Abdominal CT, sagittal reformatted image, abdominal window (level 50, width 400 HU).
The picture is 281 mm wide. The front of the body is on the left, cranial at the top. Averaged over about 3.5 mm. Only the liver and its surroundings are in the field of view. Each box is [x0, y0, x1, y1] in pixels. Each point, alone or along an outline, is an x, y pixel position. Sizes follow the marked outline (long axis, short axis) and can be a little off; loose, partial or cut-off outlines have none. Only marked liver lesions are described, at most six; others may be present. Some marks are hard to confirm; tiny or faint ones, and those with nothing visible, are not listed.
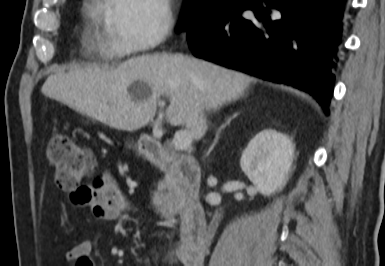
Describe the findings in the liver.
There is a rounded hypoattenuating lesion in the liver, measuring about 19 by 18 mm.
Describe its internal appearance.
It is hypoattenuating to the liver parenchyma by about 80 HU (5 versus 85 HU). Its margin is well defined.
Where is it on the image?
Its outline runs through 135,79 142,79 150,86 150,98 145,100 144,102 134,102 129,96 128,86.